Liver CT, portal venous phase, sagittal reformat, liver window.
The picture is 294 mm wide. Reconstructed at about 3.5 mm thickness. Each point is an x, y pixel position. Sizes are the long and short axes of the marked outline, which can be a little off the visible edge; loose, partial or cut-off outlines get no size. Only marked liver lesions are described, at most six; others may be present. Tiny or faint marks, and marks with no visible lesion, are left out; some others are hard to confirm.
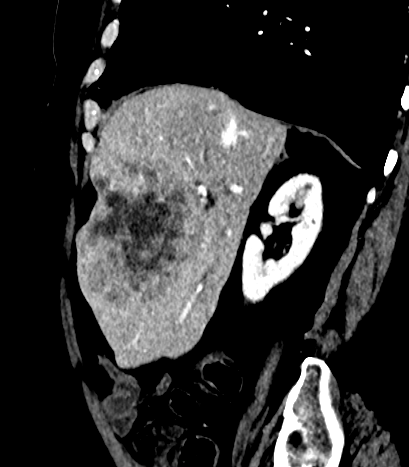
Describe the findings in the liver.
There is a lobulated hypoattenuating lesion in the liver, measuring about 102 by 83 mm overall.
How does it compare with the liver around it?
It is hypoattenuating to the liver parenchyma by about 35 HU (65 versus 100 HU). It enhances only in part, measuring from about 25 to 100 HU. It could be a cluster of lesions or two adjacent lesions that have merged.